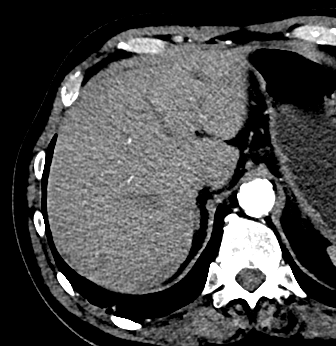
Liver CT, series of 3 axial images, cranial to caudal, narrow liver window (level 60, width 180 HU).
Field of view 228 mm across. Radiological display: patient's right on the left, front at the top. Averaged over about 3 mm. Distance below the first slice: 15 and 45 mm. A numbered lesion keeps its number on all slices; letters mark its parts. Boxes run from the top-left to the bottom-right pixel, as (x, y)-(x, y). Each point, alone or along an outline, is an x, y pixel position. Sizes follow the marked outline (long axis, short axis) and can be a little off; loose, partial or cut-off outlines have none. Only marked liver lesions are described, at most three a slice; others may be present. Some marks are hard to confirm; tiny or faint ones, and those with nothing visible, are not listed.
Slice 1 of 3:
(1) This slice shows a hypoattenuating lesion in the liver, about 8 mm. It is too small to characterize. Position: (192, 70)-(202, 79).
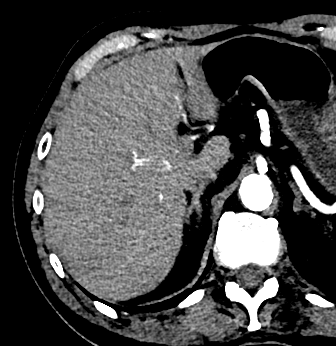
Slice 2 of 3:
No liver lesion is outlined on this slice. Liver attenuation is about 65 HU.
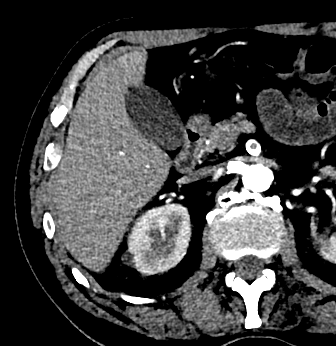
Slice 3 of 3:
No liver lesion is outlined on this slice. Liver attenuation is about 65 HU.
IMPRESSION: The scan holds one marked liver lesion.